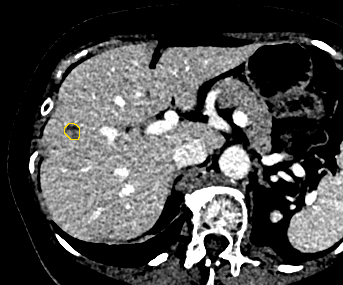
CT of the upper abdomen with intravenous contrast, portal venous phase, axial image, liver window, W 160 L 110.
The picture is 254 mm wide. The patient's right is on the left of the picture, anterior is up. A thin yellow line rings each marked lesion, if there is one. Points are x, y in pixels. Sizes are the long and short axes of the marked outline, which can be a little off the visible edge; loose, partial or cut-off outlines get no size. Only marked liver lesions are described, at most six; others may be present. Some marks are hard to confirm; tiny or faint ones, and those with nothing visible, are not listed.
There is a hypoattenuating focal lesion in the right lobe, measuring about 1.2 x 1.0 cm. It is hypoattenuating to the liver parenchyma by about 45 HU (80 versus 125 HU).